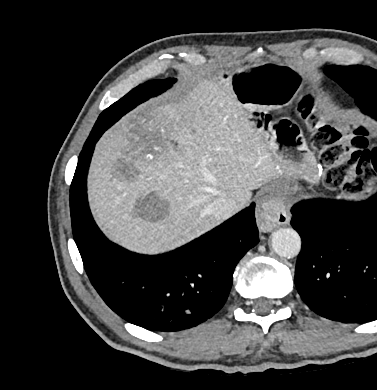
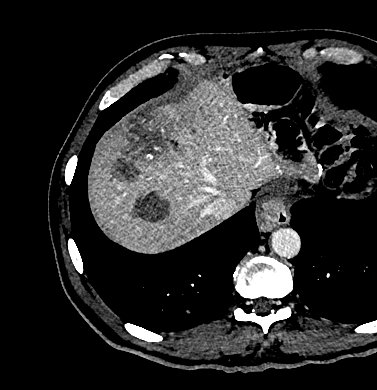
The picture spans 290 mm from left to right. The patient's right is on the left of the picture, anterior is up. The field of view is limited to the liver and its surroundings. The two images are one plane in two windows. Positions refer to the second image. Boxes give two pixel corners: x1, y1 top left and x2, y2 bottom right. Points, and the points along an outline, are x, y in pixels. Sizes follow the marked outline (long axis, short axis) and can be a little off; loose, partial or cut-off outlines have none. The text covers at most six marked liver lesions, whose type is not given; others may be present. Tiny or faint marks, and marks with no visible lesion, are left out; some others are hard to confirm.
CT of the liver, portal venous phase, axial image, shown in an abdominal window and a narrow liver window.
- Findings: Two marked liver lesions are seen on this slice. (1) Large lobulated hypoattenuating lesion mainly in the right lobe, at (147, 135). (2) Poorly enhancing, hypoattenuating lesion, 28 x 23 mm, in the right liver lobe, outline 151,192 156,193 169,204 168,214 161,220 154,222 143,219 135,215 134,213 134,205 137,199.
- Appearance: Lesion 1's attenuation is about 70 HU; the adjacent liver is about 110 HU. It enhances unevenly, from about 45 to 105 HU. It could be a cluster of lesions or two adjacent lesions that have merged.
- Impression: Two liver lesions in the right lobe on this slice.